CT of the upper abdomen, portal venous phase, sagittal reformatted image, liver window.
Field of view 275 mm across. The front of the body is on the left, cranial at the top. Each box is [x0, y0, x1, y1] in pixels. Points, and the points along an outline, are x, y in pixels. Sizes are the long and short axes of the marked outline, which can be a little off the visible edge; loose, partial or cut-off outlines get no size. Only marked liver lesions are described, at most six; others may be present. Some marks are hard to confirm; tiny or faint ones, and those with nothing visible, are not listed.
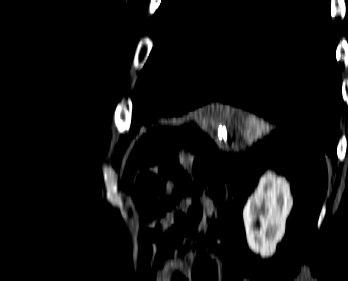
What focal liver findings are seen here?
Lesion in the liver.
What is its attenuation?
Its attenuation is heterogeneous. Its outline is notched, as when neighboring lesions touch. It contains markedly hyperattenuating material (over 1000 HU) at (222, 133).
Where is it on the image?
It lies at (224, 127).